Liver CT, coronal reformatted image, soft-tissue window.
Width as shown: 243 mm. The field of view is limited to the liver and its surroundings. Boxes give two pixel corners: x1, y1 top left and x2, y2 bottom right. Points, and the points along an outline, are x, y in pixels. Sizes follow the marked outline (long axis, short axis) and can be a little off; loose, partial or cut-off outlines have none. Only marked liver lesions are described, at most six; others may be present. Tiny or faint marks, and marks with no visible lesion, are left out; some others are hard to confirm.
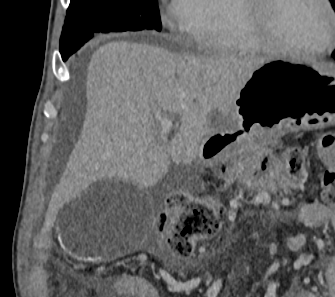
Description: There is an ovoid hypoattenuating lesion in the left lobe, measuring about 16 by 12 mm. It measures about 30 HU against about 70 HU in the liver around it. Position: x1=206 y1=107 x2=224 y2=127.
Impression: Ovoid hypoattenuating lesion, 1.6 cm, in the left lobe.